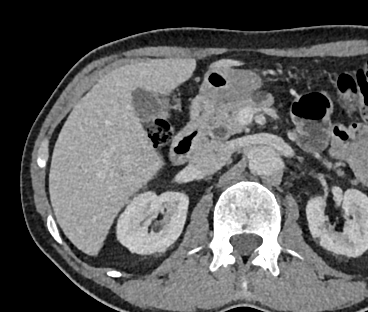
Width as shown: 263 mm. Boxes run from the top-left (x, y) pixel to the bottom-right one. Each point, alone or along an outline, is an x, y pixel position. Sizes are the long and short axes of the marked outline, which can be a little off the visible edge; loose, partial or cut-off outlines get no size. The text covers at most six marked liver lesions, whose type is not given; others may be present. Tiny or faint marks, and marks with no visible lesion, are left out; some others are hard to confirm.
CT of the upper abdomen with intravenous contrast, portal venous phase, axial slice, soft-tissue window, W 400 L 50.
Findings: This slice shows a hypoattenuating lesion in the right liver lobe, about 0.3 cm. At this size it is too small to characterize. Location on the image: (120, 171) to (122, 174).
Impression: Hypoattenuating lesion in the right liver lobe, up to 3 mm here.